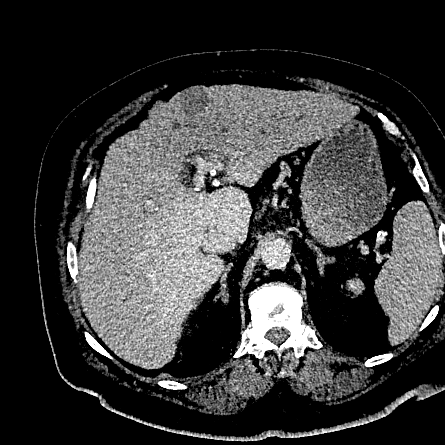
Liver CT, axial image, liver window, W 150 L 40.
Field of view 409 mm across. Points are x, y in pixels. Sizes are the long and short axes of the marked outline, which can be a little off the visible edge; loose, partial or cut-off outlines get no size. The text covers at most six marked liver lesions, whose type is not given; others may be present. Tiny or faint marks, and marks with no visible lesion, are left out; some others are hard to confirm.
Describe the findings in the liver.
This slice shows a rounded lesion in the liver, subcapsular, about 2.8 x 2.6 cm.